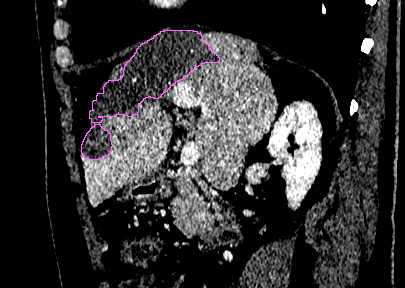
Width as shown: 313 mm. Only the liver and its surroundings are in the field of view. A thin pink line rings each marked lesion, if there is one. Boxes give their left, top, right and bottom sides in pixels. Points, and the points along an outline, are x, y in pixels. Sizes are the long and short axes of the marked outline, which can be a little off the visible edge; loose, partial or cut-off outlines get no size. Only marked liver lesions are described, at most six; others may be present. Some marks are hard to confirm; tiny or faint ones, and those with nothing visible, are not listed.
Liver CT with intravenous contrast, portal venous phase, sagittal reformat, narrow liver window (level 90, width 150 HU).
{"findings": "This plane shows two marked areas that join into one lesion outside it. (1a) Poorly enhancing, hypoattenuating part in the liver, subcapsular, 109 x 40 mm overall, at (168, 57). (1b) Poorly enhancing, hypoattenuating part, 27 x 22 mm, in the liver, subcapsular, at (97, 143).", "appearance": "Part 1a's attenuation is about 45 HU; the adjacent liver is about 95 HU. It may consist of adjoining lesions."}